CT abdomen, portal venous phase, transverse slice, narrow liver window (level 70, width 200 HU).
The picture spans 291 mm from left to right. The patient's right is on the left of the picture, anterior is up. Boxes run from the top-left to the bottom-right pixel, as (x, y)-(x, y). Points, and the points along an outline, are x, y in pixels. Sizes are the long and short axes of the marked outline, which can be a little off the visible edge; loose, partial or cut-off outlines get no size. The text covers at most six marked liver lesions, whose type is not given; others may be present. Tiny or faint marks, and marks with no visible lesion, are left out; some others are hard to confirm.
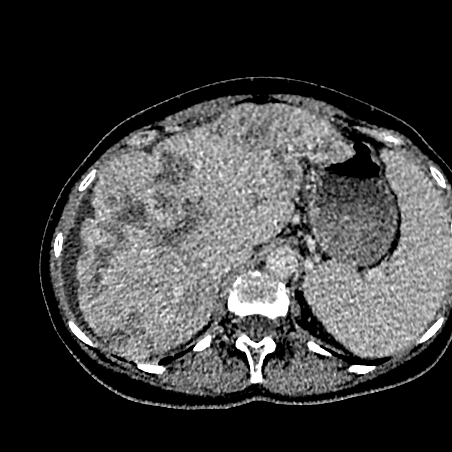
Findings: At least two marked liver lesions are seen on this slice. (1) Large hypoattenuating lesion mostly in the right hepatic lobe, at (129, 211). (2) Hypoattenuating mass lesion, in the left liver lobe, at (256, 129). Lesion 1's attenuation is about 60 HU; the adjacent liver is about 90 HU. It enhances only in part, measuring from about 30 to 95 HU. Its outline is notched, as when neighboring lesions touch.
Impression: Multiple liver lesions in both lobes.